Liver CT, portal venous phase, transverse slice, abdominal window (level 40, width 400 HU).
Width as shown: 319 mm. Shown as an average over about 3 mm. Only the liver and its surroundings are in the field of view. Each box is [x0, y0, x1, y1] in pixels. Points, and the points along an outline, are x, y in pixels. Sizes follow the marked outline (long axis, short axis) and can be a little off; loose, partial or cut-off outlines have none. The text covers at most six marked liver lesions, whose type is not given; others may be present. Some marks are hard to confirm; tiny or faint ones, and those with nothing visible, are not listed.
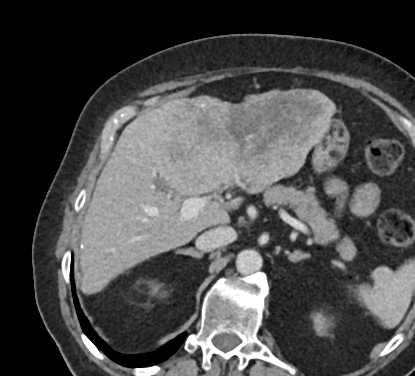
Findings: There is a large hypoattenuating lesion in the left lobe, subcapsular. It measures about 60 HU against about 100 HU in the liver around it. It is partially enhancing, ranging from about 30 to 95 HU. It may consist of adjoining lesions. Location on the image: (262, 131).
Impression: Large hypoattenuating lesion in the left lobe on this slice.